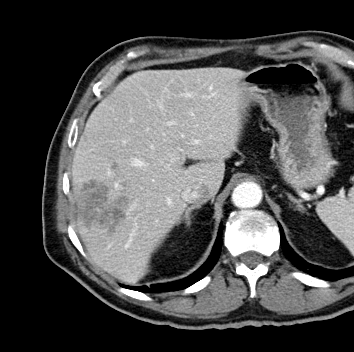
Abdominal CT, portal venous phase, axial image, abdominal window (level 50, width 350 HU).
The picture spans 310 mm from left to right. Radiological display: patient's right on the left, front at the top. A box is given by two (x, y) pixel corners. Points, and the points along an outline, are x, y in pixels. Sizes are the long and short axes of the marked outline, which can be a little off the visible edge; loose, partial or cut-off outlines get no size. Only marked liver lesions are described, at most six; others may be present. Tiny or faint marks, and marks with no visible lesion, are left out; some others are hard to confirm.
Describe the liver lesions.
Two focal liver lesions are marked on this slice. (1) Hypoattenuating mass lesion, 51 x 47 mm, in the right lobe, within (72, 180)-(127, 232). (2) 4 mm hypoattenuating lesion in the right liver lobe, within (113, 164)-(115, 167). At this size, lesion 2 is too small to characterize.
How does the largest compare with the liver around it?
Lesion 1 is hypoattenuating to the liver parenchyma by about 50 HU (65 versus 115 HU).